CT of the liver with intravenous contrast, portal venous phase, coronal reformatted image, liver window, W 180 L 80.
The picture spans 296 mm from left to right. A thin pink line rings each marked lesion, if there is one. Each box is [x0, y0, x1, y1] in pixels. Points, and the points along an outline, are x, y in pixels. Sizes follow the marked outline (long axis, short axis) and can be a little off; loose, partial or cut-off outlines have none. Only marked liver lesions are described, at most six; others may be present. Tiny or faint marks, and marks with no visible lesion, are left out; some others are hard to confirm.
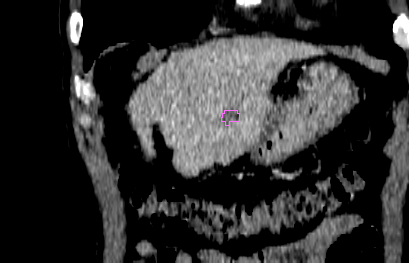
{"findings": "This plane shows a hypoattenuating lesion in the left hepatic lobe, about 1.2 x 0.9 cm.", "appearance": "It measures about 60 HU against about 100 HU in the liver around it.", "impression": "Hypoattenuating lesion in the left hepatic lobe, up to 1.2 cm here."}